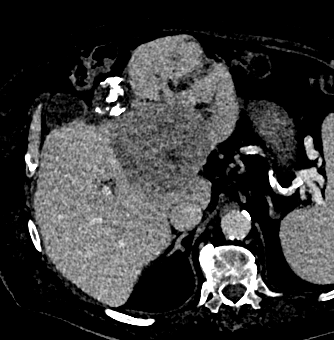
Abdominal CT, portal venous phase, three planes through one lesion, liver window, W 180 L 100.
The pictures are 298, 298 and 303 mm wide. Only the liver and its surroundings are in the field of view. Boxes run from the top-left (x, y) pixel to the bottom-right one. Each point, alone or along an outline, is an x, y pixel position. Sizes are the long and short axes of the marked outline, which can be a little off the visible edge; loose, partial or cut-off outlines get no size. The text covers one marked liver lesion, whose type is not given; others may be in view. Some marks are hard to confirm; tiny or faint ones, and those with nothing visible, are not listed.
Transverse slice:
Large hypoattenuating mass in the liver. It measures about 75 HU against about 100 HU in the liver around it. Its attenuation is heterogeneous, from about 40 to 105 HU. A markedly hyperattenuating focus of over 1000 HU lies within it at (113, 93). It lies at (161, 146).
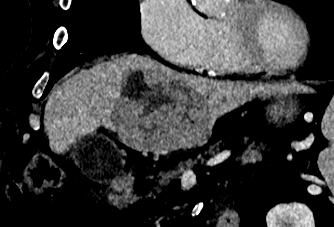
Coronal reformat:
92 by 77 mm. It lies within (111, 68) to (211, 154).
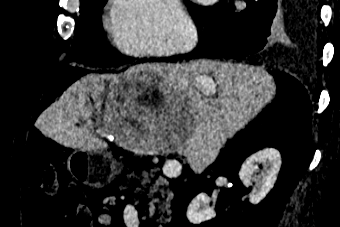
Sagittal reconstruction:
89 by 75 mm. Position: (98, 68) to (196, 154).
Summary: Large hypoattenuating mass in the liver.